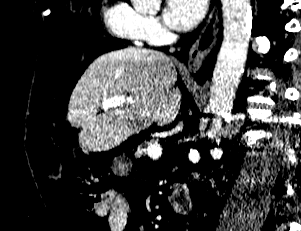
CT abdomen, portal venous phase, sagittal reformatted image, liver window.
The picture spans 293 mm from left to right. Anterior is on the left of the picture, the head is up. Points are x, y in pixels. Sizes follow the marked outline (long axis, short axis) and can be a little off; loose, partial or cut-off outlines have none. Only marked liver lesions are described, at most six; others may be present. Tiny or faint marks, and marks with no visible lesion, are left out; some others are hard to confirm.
On this image: This plane shows a hypoattenuating focal lesion in the left hepatic lobe. It measures about 65 HU against about 95 HU in the liver around it. Position: (134, 123).
Summary: Hypoattenuating focal lesion in the left hepatic lobe.